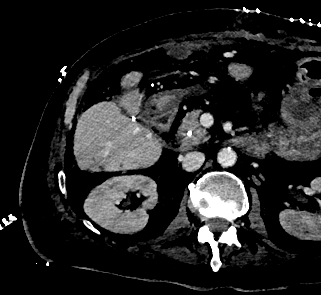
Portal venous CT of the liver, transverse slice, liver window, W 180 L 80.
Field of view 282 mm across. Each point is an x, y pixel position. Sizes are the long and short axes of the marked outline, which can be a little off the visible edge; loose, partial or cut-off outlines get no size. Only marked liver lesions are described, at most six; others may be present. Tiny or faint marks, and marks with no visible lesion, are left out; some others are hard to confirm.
- Findings: No liver lesion is outlined on this slice.